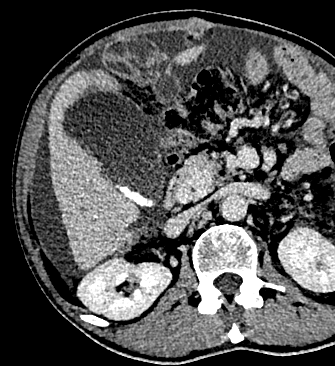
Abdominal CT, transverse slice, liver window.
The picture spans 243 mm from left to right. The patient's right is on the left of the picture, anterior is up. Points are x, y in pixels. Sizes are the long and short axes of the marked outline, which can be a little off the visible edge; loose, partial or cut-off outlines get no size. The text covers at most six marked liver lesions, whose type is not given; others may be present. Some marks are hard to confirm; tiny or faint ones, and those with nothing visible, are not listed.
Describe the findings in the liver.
There is a hypoattenuating focal lesion in the right lobe. It is larger on the slices above.
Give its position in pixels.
Location on the image: (136, 232).